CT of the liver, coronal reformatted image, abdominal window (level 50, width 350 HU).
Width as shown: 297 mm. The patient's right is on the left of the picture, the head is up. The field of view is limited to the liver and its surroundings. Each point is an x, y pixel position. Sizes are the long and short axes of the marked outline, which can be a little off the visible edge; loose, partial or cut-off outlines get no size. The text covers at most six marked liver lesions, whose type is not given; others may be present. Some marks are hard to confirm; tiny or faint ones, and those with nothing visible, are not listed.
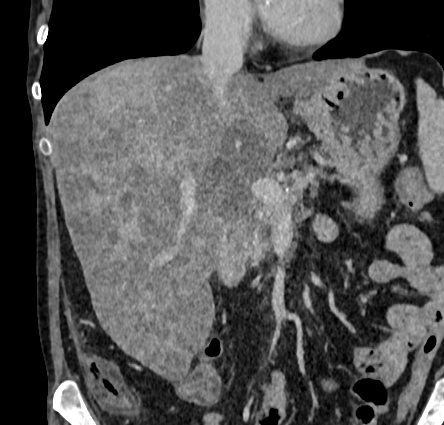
Description: One marked liver lesion appears as at least two separate parts on this plane. (1a) Large heterogeneous part mainly in the right lobe, abutting the liver capsule, at (146, 196). (1b) Hypoattenuating part, 6.6 x 3.5 cm, in the liver, at (223, 189). Part 1a's attenuation is heterogeneous, from about 20 to 80 HU. Its outline is notched, as when neighboring lesions touch.